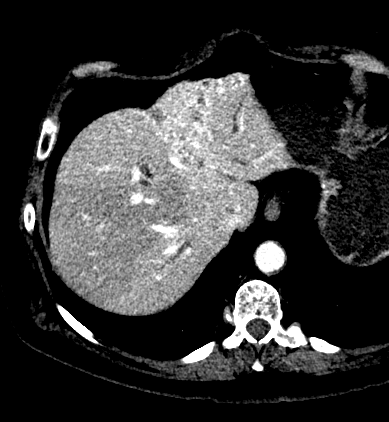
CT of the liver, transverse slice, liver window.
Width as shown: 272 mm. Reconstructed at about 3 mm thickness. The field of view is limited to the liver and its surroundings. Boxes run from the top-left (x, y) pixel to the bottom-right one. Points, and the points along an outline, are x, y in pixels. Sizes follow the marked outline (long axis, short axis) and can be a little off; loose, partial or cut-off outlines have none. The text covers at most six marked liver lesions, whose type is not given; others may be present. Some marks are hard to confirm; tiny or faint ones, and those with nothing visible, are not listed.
- Findings: Hypoattenuating lesion in the liver, about 5 mm.
- Position: Its bounding box is (197, 160) to (202, 165).
- Impression: Hypoattenuating lesion in the liver, up to 5 mm here.